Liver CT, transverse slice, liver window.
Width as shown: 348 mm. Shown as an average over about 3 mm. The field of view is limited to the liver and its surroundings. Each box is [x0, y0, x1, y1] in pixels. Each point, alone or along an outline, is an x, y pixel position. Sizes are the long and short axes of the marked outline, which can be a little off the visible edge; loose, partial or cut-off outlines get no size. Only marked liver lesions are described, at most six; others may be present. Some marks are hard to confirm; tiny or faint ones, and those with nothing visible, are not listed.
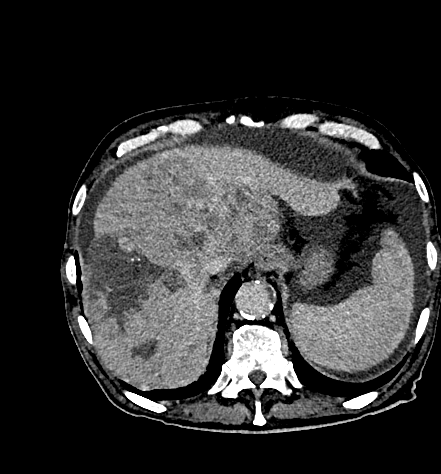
At least two marked liver lesions are seen on this slice. (1) Ovoid heterogeneous mass, 130 by 80 mm, mainly in the right lobe, within [85, 234, 203, 381]. (2) Large heterogeneous mass, in the liver, at (248, 222).